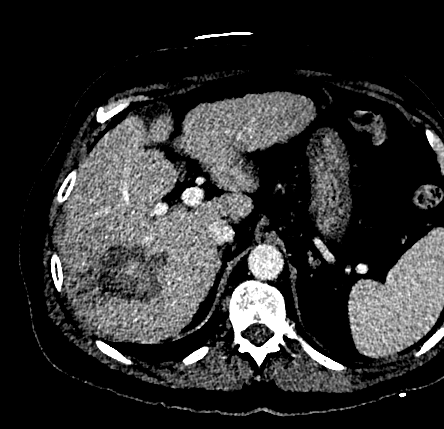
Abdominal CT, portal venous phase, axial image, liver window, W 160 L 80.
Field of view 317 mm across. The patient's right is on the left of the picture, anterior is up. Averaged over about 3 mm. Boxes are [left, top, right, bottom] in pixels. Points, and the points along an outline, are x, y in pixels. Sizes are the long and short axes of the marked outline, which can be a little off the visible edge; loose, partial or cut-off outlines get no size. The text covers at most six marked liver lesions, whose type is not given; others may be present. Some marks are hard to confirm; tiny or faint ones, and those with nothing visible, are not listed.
Description: Large hypoattenuating lesion in the right liver lobe. Its attenuation is about 50 HU; the adjacent liver is about 85 HU. It enhances only in part, measuring from about 15 to 80 HU. It lies at (128, 272).
IMPRESSION: Large hypoattenuating lesion in the right liver lobe on this slice.